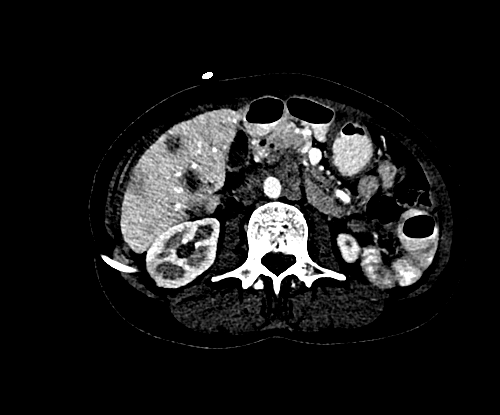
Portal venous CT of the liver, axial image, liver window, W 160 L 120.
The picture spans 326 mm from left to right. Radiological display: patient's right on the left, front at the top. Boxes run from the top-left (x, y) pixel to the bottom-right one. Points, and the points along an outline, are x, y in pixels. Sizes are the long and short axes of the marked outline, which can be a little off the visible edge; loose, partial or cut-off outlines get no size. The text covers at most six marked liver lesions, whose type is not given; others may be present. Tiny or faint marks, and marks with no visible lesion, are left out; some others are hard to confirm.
- Findings: There are three marked areas on this slice; they are parts of two liver lesions. (1a) Hypoattenuating, poorly enhancing part, in the right hepatic lobe, at (191, 181). This slice passes near its lower end. (1b) Hypoattenuating part in the right lobe, at (199, 210). It is larger on the slices above. (2) 11 x 11 mm rounded hypoattenuating focal lesion in the right liver lobe, toward the front, within (165, 136) to (180, 151).
- Appearance: Part 1a's attenuation is about 55 HU; the adjacent liver is about 140 HU.
- Impression: Multiple liver lesions in the right lobe. All are hypoattenuating to the liver.